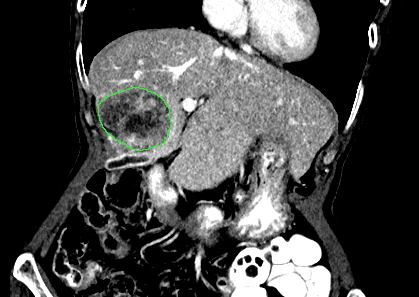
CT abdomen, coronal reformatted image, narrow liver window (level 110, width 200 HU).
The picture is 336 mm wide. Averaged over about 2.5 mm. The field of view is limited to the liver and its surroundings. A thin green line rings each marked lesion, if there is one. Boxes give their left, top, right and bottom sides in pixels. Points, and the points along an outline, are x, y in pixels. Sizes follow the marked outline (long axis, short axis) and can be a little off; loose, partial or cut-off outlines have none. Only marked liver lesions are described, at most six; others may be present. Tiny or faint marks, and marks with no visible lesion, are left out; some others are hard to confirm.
Findings: This plane shows a hypoattenuating lesion in the liver, about 6.0 x 4.7 cm. It measures about 80 HU against about 130 HU in the liver around it. Its attenuation is heterogeneous, from about 35 to 130 HU.
Impression: Hypoattenuating lesion in the liver, 6.0 cm on this plane.